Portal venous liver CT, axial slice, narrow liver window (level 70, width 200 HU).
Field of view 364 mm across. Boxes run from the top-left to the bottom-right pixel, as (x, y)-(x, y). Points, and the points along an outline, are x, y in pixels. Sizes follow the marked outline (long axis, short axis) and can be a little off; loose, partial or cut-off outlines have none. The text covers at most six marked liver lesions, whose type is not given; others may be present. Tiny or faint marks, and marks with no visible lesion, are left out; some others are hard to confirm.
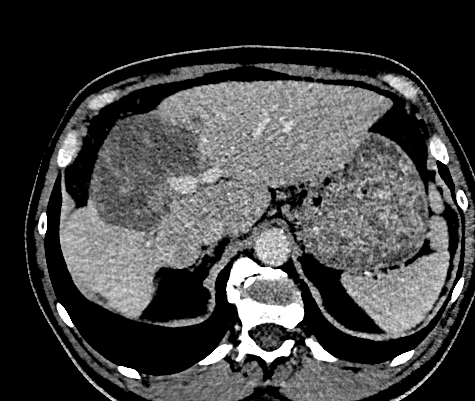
- Findings: One marked liver lesion appears as at least two separate parts on this slice. (1a) Hypoattenuating, poorly enhancing part, 9.8 x 7.3 cm, mainly in the right lobe, abutting the liver capsule, outline (150, 114) (157, 115) (174, 124) (184, 125) (195, 133) (197, 136) (199, 170) (196, 174) (169, 176) (166, 179) (166, 184) (172, 195) (170, 212) (154, 229) (150, 231) (136, 231) (103, 220) (97, 213) (93, 204) (91, 189) (95, 171) (111, 132) (120, 123) (126, 120). (1b) Hypoattenuating part, 0.9 x 0.7 cm, in the liver, outline (194, 115) (200, 117) (201, 124) (194, 123) (191, 120) (192, 116).
- Appearance: Part 1a measures about 40 HU against about 90 HU in the liver around it.